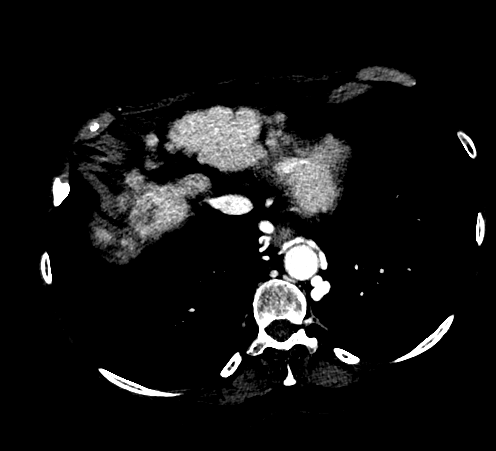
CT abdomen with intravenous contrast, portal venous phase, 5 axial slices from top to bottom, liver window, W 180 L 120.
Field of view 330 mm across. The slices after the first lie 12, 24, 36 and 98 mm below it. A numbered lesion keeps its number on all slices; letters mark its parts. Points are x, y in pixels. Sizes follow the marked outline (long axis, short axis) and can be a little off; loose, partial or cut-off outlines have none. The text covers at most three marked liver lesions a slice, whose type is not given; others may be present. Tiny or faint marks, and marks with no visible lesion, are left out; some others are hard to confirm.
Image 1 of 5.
(1) Hypoattenuating mass in the right lobe. It measures about 80 HU against about 155 HU in the liver around it. It is partially enhancing, ranging from about 30 to 130 HU. Position: (118, 236).
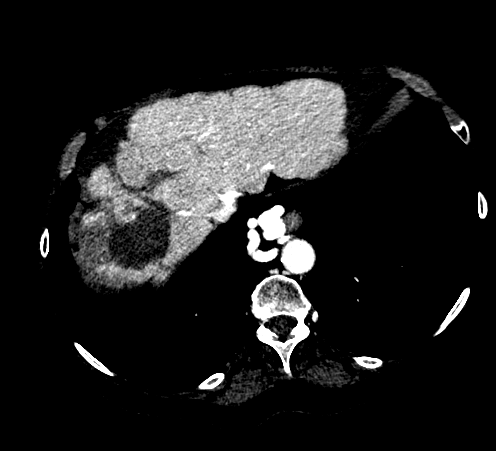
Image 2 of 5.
(1) There is a large hypoattenuating lesion in the right liver lobe. It measures about 55 HU against about 140 HU in the liver around it. It is partially enhancing, ranging from about 35 to 100 HU. Location on the image: (133, 244).
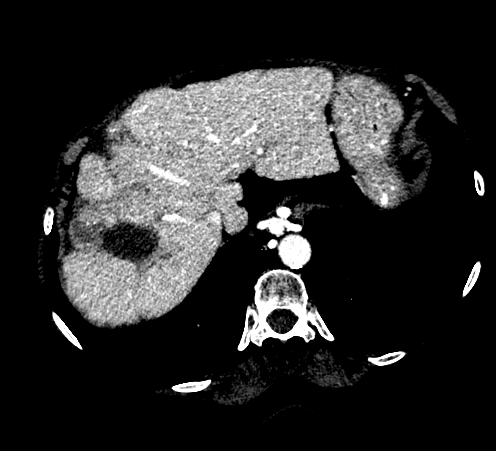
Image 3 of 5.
(1) A hypoattenuating lesion is seen in the right hepatic lobe; it measures about 60 by 25 mm on this slice. It measures about 50 HU against about 140 HU in the liver around it. It enhances only in part.
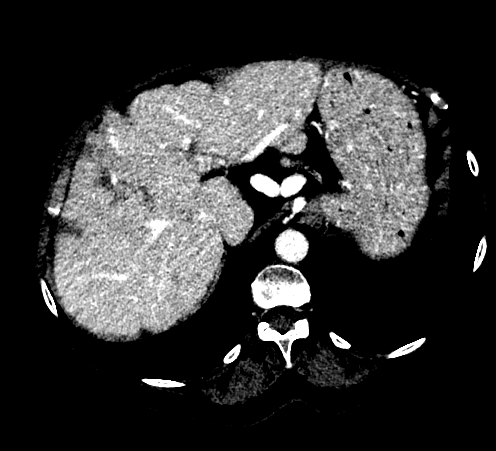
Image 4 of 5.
(1) A hypoattenuating lesion is seen in the right hepatic lobe. It is larger on the slices above. It lies at (76, 231).
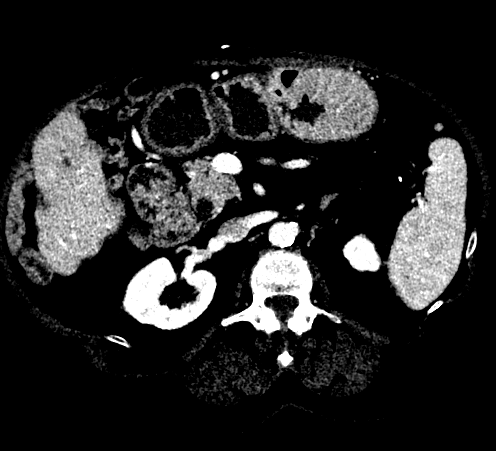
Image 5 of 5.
(2) There is a hypoattenuating lesion in the right lobe, measuring about 5 mm. At this size it is too small to characterize. Position: (66, 162).
Conclusion: These slices show two marked liver lesions in the right lobe.